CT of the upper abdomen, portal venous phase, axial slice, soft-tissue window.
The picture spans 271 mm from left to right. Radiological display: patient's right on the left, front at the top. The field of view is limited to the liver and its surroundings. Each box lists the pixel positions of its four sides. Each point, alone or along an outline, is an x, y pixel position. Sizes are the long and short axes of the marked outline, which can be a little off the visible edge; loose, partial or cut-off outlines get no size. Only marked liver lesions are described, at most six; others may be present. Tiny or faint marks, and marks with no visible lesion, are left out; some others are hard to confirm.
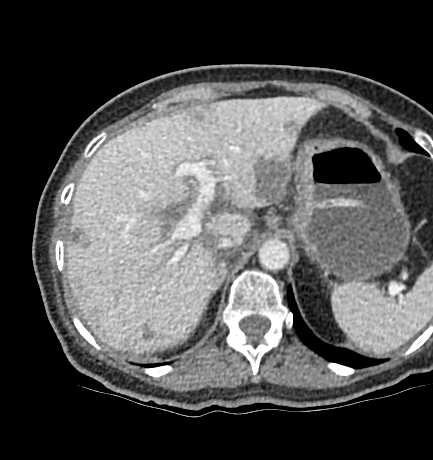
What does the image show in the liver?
At least six marked liver lesions are seen on this slice. (1) Oval poorly enhancing, hypoattenuating lesion, 3.0 x 2.2 cm, in the liver, within left=253, top=157, right=288, bottom=202. (2) Rounded poorly enhancing, hypoattenuating focal lesion, in the liver, at (208, 240). It is larger on the slices above. (3) 1.2 x 0.8 cm poorly enhancing, hypoattenuating focal lesion in the right liver lobe, within left=70, top=230, right=87, bottom=245. (4) Hypoattenuating lesion, in the right hepatic lobe, posteriorly, at (147, 332). It is larger on the slices above. (5) Hypoattenuating focal lesion, in the left liver lobe, at (200, 115). It is larger on the slices below. (6) Hypoattenuating lesion in the left lobe, at (288, 125).
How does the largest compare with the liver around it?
Lesion 1's attenuation is about 45 HU; the adjacent liver is about 130 HU.